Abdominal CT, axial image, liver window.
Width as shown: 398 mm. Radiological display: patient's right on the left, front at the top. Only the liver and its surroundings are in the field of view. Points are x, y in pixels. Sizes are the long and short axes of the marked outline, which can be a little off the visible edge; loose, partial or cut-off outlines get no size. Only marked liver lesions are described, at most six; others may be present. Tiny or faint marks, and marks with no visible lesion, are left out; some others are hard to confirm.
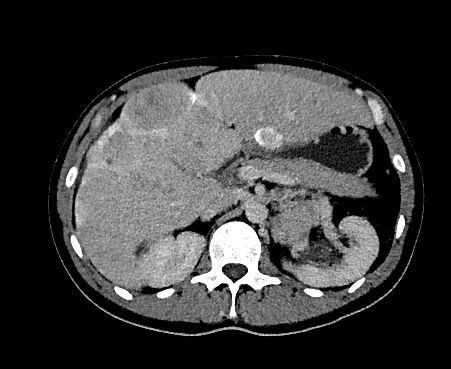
At least two marked liver lesions are seen on this slice. (1) Slightly hypoattenuating lesion in the liver, at (150, 110). (2) 22 x 17 mm oval hyperattenuating lesion in the left lobe, at (267, 137). Lesion 1 measures about 75 HU against about 85 HU in the liver around it.